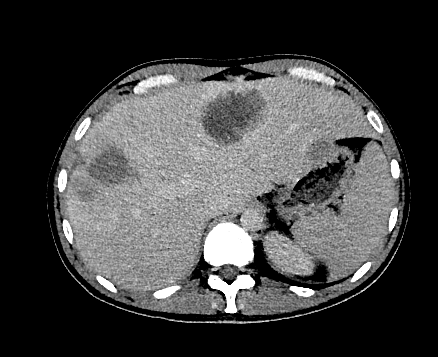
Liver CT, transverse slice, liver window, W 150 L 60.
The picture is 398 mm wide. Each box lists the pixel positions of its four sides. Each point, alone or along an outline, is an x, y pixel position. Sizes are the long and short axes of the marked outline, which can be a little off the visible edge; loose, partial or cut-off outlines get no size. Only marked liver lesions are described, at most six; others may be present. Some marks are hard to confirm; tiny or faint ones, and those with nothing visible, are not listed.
On this image: This slice shows three marked liver lesions. (1) Large slightly hypoattenuating lesion, in the right liver lobe, at (108, 160). (2) Hypoattenuating mass lesion, 60 x 44 mm, in the left liver lobe, within left=202, top=90, right=264, bottom=144. (3) Mildly hypoattenuating lesion, 22 x 17 mm, in the left hepatic lobe, within left=307, top=140, right=329, bottom=162. Lesion 1 measures about 65 HU against about 80 HU in the liver around it.
IMPRESSION: Multiple liver lesions in both lobes. All are hypoattenuating to the liver.